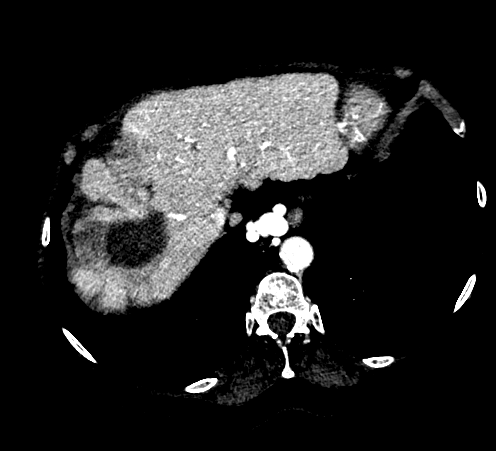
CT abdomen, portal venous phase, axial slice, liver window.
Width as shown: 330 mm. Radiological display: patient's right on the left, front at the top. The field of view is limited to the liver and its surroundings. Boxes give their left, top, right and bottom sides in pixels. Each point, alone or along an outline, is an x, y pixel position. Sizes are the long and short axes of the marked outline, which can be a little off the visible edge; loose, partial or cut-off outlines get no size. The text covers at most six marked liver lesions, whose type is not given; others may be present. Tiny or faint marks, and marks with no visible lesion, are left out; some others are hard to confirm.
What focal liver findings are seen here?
Hypoattenuating lesion in the right liver lobe, about 6.4 x 3.5 cm.
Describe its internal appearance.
It is hypoattenuating to the liver parenchyma by about 90 HU (50 versus 140 HU). It is partially enhancing, ranging from about 30 to 95 HU.
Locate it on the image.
Outline: (151, 210) (158, 211) (163, 214) (167, 239) (162, 252) (156, 258) (140, 267) (118, 265) (112, 263) (105, 256) (88, 254) (78, 247) (72, 237) (75, 226) (83, 220) (91, 219) (106, 222) (137, 220) (144, 217).